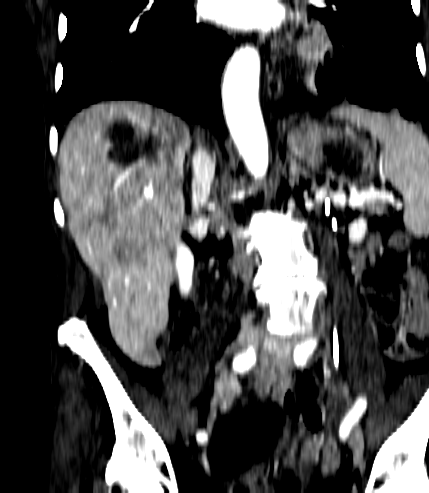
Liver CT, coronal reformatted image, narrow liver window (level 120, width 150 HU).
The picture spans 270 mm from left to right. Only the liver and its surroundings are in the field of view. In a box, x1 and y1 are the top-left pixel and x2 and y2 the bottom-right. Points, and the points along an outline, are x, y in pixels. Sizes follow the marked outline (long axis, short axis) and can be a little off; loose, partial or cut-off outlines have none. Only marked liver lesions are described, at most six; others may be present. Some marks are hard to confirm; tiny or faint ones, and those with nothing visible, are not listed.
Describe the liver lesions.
A lobulated hypoattenuating mass is seen in the right lobe; it measures about 35 by 27 mm overall on this plane.
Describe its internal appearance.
It measures about 55 HU against about 125 HU in the liver around it. Its outline is notched, as when neighboring lesions touch. It is well defined.
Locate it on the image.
Outline: 114,119 127,119 132,127 136,127 140,135 152,135 157,143 154,158 138,158 133,166 116,166 115,162 110,162 108,151 112,143 107,138 107,127 111,126.